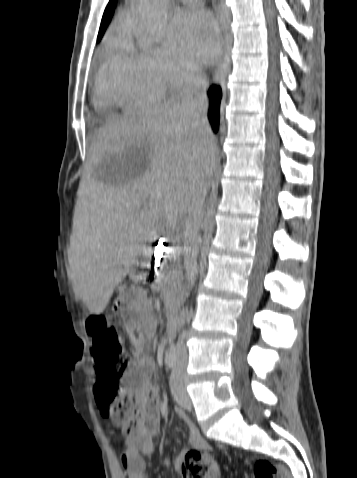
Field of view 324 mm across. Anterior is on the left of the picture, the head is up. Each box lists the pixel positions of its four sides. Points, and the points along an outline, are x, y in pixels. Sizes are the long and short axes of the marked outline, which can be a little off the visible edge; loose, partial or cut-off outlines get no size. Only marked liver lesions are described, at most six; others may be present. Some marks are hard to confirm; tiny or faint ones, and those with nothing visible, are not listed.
Abdominal CT, sagittal reformat, soft-tissue window, W 400 L 50.
On this image: There is a large hypoattenuating lesion in the left lobe. Its attenuation is about 40 HU; the adjacent liver is about 80 HU. Position: (125, 155).
Summary: Large hypoattenuating lesion in the left lobe on this plane.